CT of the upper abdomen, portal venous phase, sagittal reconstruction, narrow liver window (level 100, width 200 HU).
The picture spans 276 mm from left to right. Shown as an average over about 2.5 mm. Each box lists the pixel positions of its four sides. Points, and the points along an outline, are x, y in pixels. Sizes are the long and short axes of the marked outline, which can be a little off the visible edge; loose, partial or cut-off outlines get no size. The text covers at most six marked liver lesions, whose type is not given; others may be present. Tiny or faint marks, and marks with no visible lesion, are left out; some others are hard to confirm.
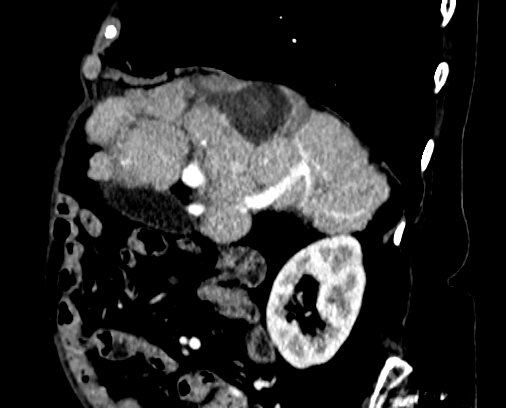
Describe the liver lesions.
There is a hypoattenuating, poorly enhancing mass lesion in the right liver lobe, subcapsular, measuring about 44 x 36 mm.
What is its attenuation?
It measures about 45 HU against about 115 HU in the liver around it.
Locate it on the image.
Its bounding box is left=211, top=81, right=291, bottom=145.